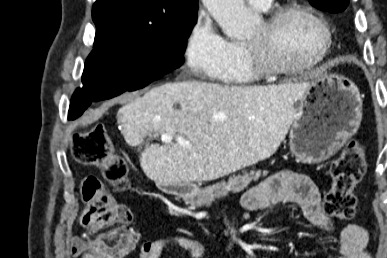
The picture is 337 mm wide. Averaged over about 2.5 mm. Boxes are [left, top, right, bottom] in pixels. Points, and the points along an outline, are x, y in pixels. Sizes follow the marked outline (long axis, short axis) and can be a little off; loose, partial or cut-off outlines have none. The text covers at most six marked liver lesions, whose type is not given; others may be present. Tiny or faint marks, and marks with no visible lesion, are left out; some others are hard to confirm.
Portal venous abdominal CT, coronal reformatted image, soft-tissue window.
On this image: Two focal liver lesions are marked on this plane. (1) 0.9 cm hypoattenuating lesion in the liver, within [293, 100, 301, 109]. (2) 0.8 cm hypoattenuating focal lesion in the liver, within [173, 102, 180, 109]. Lesion 2 is too small to characterize.
IMPRESSION: Multiple liver lesions, up to 9 mm here.